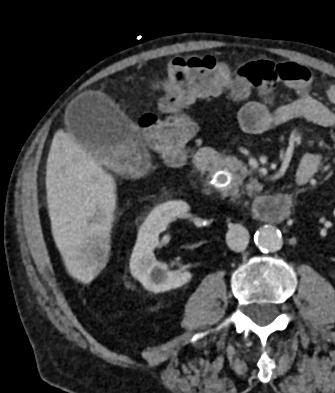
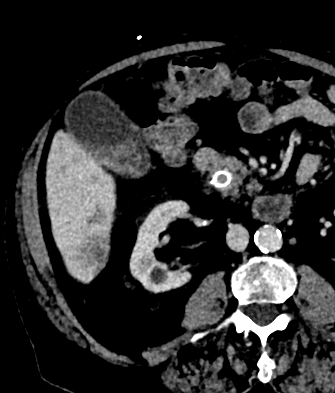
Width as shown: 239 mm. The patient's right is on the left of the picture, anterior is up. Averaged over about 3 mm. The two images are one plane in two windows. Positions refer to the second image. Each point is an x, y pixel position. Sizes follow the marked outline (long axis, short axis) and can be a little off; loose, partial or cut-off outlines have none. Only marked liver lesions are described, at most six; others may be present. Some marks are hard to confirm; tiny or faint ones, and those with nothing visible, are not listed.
Abdominal CT, portal venous phase, axial image, soft-tissue window, then liver window.
This slice shows a hypoattenuating lesion in the right lobe, subcapsular, about 28 x 23 mm. Its attenuation is about 70 HU; the adjacent liver is about 105 HU.